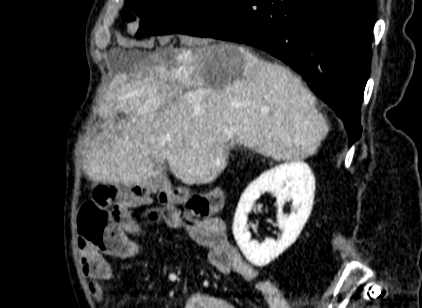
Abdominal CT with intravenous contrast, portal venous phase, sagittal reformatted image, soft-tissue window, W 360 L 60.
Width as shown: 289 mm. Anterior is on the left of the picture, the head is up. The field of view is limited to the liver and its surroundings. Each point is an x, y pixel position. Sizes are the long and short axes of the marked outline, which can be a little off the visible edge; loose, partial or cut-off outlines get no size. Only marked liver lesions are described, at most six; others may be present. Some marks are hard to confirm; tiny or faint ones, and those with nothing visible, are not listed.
Description: This plane shows a hypoattenuating, poorly enhancing mass lesion in the right liver lobe, abutting the liver capsule, about 35 x 31 mm. It is hypoattenuating to the liver parenchyma by about 65 HU (50 versus 115 HU).
IMPRESSION: Hypoattenuating, poorly enhancing mass lesion in the right liver lobe, 3.5 cm on this plane.